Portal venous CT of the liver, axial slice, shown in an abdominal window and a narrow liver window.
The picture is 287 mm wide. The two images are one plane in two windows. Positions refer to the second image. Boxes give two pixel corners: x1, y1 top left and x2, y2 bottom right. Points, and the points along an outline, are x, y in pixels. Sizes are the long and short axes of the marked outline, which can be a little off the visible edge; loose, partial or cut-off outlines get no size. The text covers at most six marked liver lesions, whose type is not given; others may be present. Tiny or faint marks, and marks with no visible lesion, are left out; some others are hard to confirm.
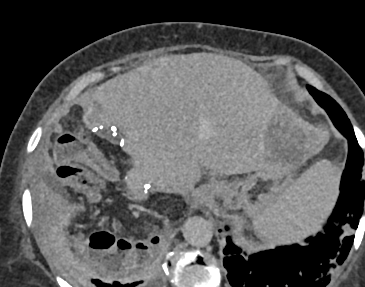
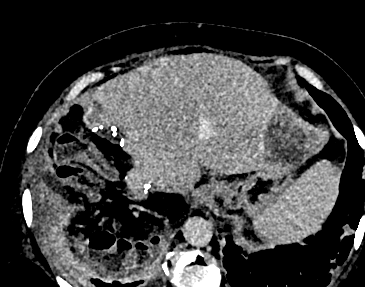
Two focal liver lesions are marked on this slice. (1) Poorly enhancing, hypoattenuating mass in the liver, at (285, 142). (2) Hypoattenuating lesion, in the liver, at (97, 107). This slice passes near its upper end. Lesion 1's attenuation is about 50 HU; the adjacent liver is about 80 HU.